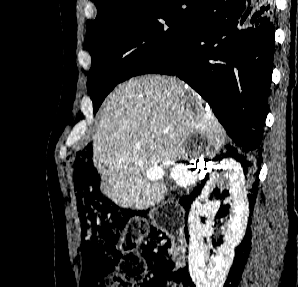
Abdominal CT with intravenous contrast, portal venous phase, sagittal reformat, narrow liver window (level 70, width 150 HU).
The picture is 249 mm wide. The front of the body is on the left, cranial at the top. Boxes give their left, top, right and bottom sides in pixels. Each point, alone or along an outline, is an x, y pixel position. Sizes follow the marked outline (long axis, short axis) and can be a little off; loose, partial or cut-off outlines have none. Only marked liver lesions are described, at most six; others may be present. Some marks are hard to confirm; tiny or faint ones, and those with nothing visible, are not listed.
Findings: This plane shows at least two marked liver lesions. (1) Rounded poorly enhancing, hypoattenuating lesion, 2.6 x 2.3 cm, in the right hepatic lobe, toward the back, outline (193, 132) (203, 133) (208, 140) (213, 144) (214, 150) (209, 155) (198, 158) (197, 157) (190, 158) (187, 156) (185, 151) (185, 141) (189, 135). (2) Oval hypoattenuating focal lesion, 2.4 x 1.5 cm, in the right lobe, toward the back, outline (185, 91) (190, 92) (197, 98) (201, 106) (200, 114) (193, 115) (186, 111) (182, 103) (179, 101) (179, 96). Lesion 1's attenuation is about 55 HU; the adjacent liver is about 90 HU.
IMPRESSION: Multiple liver lesions in the right lobe, up to 2.6 cm here.